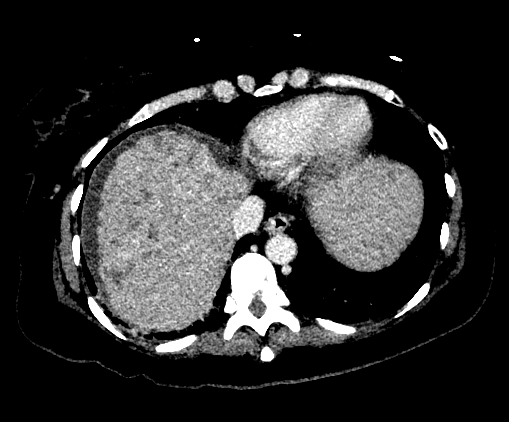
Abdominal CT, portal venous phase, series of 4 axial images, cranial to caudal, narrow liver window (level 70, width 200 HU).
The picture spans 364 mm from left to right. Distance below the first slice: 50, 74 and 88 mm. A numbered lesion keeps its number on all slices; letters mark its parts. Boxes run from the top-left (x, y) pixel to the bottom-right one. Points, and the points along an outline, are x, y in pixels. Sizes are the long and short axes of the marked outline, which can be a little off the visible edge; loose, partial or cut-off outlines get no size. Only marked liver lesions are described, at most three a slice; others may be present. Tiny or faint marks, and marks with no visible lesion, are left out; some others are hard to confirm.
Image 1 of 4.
This slice shows at least two marked liver lesions. (1) Hypoattenuating lesion in the right hepatic lobe, posteriorly, at (115, 274). (2) Mildly hypoattenuating lesion, in the liver, at (160, 141). Lesion 1 measures about 60 HU against about 95 HU in the liver around it.
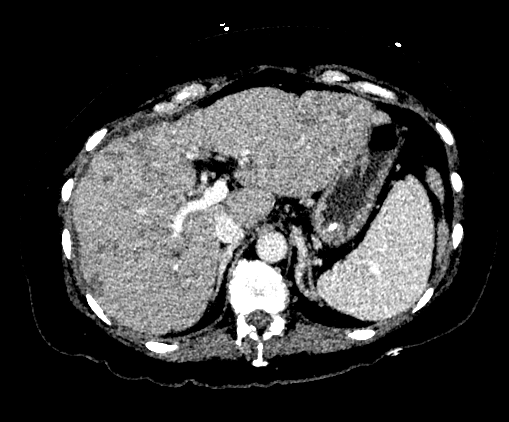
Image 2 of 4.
Two focal liver lesions are marked on this slice. (3) 12 by 9 mm oval hypoattenuating, poorly enhancing lesion in the right liver lobe, toward the back, within (90, 276) to (102, 292). (4) 3 mm hypoattenuating lesion in the left hepatic lobe, within (332, 148) to (335, 152). Lesion 4 is too small to characterize. Lesion 3's attenuation is about 60 HU; the adjacent liver is about 95 HU.
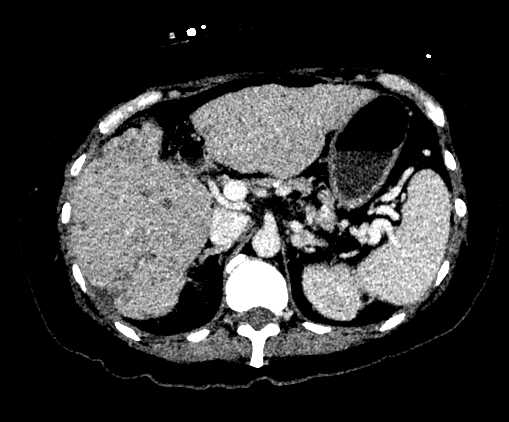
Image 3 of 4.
This slice shows at least three marked liver lesions. (5) Hypoattenuating lesion in the right hepatic lobe, at (141, 260). (6) 7 mm hypoattenuating lesion in the right lobe, within (164, 199) to (171, 208). (7) Hypoattenuating lesion, 6 mm, in the right hepatic lobe, within (80, 221) to (86, 229). At this size, lesions 6 and 7 are too small to characterize. Lesion 5 measures about 65 HU against about 95 HU in the liver around it.
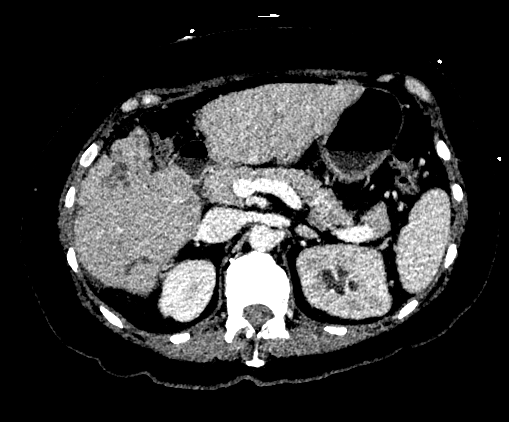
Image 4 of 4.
This slice shows two marked liver lesions. (8) Ovoid hypoattenuating, poorly enhancing lesion, 20 by 13 mm, in the right lobe, within (106, 162) to (128, 187). (5) Hypoattenuating lesion, in the right liver lobe, at (145, 260). This slice passes near its lower end. Lesion 8's attenuation is about 55 HU; the adjacent liver is about 90 HU.
Impression: More than 15 liver lesions are marked in the scan in both lobes.